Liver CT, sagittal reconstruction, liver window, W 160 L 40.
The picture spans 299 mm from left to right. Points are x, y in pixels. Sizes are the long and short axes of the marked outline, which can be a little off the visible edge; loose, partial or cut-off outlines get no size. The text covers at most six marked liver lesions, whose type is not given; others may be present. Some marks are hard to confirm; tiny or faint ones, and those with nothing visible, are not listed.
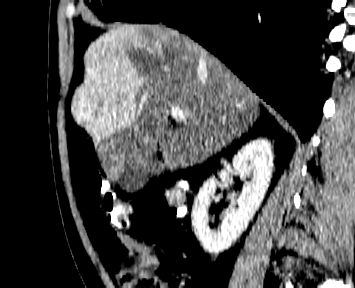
Two focal liver lesions are marked on this plane. (1) Large lesion, in the left liver lobe, abutting the liver capsule, at (99, 97). (2) Lesion in the left hepatic lobe, at (140, 58). This plane passes near its edge.